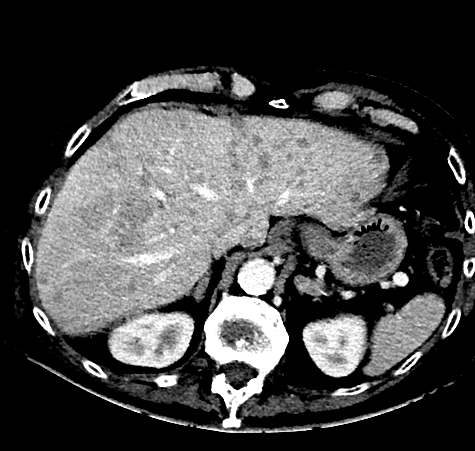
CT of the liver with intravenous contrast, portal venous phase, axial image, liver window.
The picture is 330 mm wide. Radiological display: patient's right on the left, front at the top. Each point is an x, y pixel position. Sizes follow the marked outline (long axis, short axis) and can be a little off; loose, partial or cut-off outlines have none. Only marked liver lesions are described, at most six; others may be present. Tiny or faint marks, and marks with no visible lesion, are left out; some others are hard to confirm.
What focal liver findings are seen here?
This slice shows at least six marked liver lesions. (1) Lobulated hypoattenuating mass lesion in the right liver lobe, at (135, 210). This slice passes near its upper end. (2) Hypoattenuating lesion, in the left hepatic lobe, at (263, 161). This slice passes near its lower end. (3) 8 x 6 mm hypoattenuating lesion in the left lobe, at (378, 156). (4) 6 mm hypoattenuating lesion in the left lobe, at (256, 140). (5) 6 mm hypoattenuating lesion in the left liver lobe, at (355, 196). (6) 6 x 4 mm hypoattenuating focal lesion in the left liver lobe, at (302, 142). Lesions 3, 4, 5 and 6 are too small to characterize.
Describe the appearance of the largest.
Lesion 1's attenuation is about 90 HU; the adjacent liver is about 110 HU. It may consist of adjoining lesions.